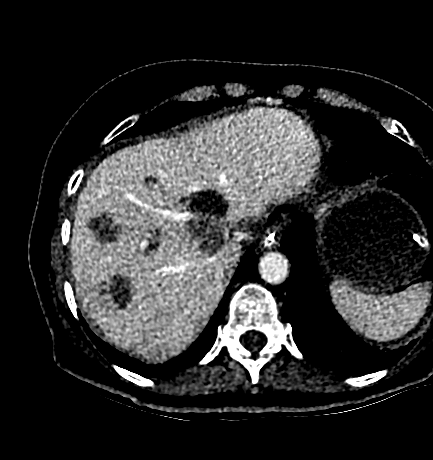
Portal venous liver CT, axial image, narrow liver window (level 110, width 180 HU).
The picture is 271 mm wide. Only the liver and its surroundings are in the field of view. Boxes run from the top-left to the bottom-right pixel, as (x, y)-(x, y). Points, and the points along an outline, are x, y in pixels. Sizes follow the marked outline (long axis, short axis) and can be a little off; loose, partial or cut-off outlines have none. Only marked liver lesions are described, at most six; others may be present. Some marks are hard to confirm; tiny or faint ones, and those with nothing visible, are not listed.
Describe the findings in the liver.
Four focal liver lesions are marked on this slice. (1) Hypoattenuating lesion, 40 x 26 mm, in the liver, within (183, 191)-(227, 254). (2) 22 x 20 mm rounded hypoattenuating, poorly enhancing focal lesion in the right lobe, toward the back, within (101, 273)-(133, 307). (3) 21 x 18 mm rounded poorly enhancing, hypoattenuating lesion in the right hepatic lobe, within (88, 214)-(120, 241). (4) 9 x 7 mm hypoattenuating focal lesion in the liver, within (144, 176)-(157, 187). At this size, lesion 4 is too small to characterize.
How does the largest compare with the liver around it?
Lesion 1's attenuation is about 55 HU; the adjacent liver is about 130 HU. It is partially enhancing. Its margin is well defined.